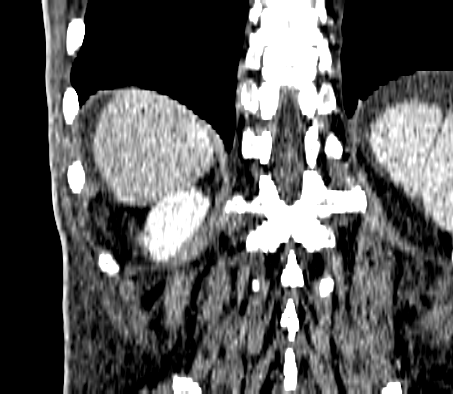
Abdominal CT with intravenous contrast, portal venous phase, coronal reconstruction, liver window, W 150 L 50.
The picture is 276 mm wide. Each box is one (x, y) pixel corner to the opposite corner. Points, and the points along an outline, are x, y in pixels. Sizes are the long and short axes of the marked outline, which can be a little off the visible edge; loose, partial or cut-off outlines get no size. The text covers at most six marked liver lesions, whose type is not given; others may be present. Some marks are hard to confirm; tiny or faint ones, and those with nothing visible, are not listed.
Findings: A hyperattenuating lesion is seen in the right hepatic lobe, subcapsular. It measures about 110 HU against about 80 HU in the liver around it. Location on the image: (198, 134).
Summary: Hyperattenuating lesion in the right hepatic lobe.